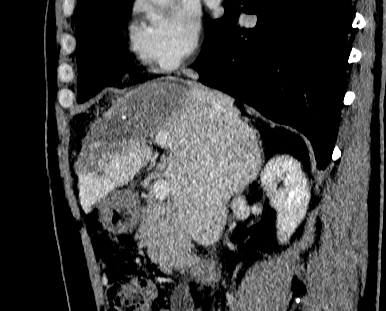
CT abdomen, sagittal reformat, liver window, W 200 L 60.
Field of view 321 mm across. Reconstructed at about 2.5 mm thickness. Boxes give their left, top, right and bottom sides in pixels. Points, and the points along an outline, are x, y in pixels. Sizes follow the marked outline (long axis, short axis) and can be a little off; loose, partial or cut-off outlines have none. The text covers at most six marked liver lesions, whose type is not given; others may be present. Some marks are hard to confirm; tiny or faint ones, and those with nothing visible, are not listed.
- Findings: A hypoattenuating mass lesion is seen in the liver; it measures about 114 by 44 mm overall on this plane.
- Appearance: It measures about 45 HU against about 85 HU in the liver around it. It may consist of adjoining lesions.
- Position: Its edge follows (158, 83) (179, 85) (186, 95) (179, 110) (159, 120) (159, 128) (133, 129) (151, 130) (151, 141) (129, 141) (123, 152) (109, 154) (99, 176) (77, 172) (76, 161) (89, 141) (95, 121) (115, 114) (122, 104) (120, 97) (129, 97) (131, 93) (139, 93) (140, 88).
- Impression: Hypoattenuating mass lesion in the liver, up to 11.4 cm here.